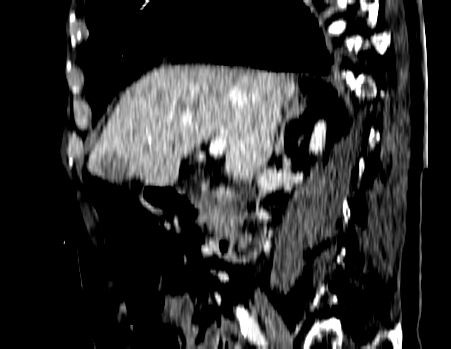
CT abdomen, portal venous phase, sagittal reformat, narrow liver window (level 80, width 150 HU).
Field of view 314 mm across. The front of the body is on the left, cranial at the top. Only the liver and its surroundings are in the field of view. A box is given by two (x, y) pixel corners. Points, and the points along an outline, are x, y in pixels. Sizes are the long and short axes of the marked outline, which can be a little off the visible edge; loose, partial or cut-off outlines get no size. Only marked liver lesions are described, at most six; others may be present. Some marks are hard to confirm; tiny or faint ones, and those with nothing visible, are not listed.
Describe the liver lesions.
This plane shows an oval hypoattenuating focal lesion in the left hepatic lobe, about 2.4 x 1.8 cm.
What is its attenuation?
It is hypoattenuating to the liver parenchyma by about 30 HU (75 versus 105 HU).
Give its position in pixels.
It lies within (100, 151)-(129, 179).